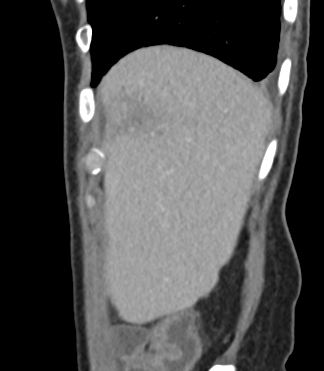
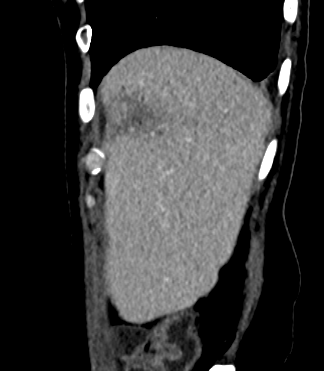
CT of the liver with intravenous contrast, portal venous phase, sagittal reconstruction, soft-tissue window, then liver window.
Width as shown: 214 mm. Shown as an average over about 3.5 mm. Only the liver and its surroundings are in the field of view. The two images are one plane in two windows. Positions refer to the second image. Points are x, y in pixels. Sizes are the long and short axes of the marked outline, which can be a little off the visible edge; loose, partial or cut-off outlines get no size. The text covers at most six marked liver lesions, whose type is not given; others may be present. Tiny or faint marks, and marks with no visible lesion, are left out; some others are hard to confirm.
There is a rounded hypoattenuating mass in the right hepatic lobe, measuring about 3.7 x 3.3 cm. It measures about 75 HU against about 100 HU in the liver around it.